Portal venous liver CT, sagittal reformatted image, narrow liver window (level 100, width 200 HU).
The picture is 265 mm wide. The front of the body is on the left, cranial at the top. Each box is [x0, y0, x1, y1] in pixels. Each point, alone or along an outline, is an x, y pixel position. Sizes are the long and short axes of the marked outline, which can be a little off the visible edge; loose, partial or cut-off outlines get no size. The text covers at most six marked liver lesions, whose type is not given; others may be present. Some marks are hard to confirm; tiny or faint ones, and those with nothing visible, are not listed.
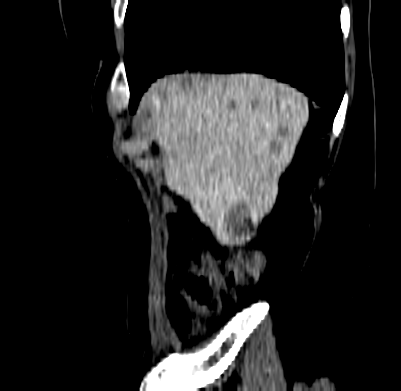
{"findings": "At least five marked liver lesions are seen on this plane. (1) Hypoattenuating lesion in the right lobe, at (238, 222). This plane passes near its edge. (2) Hypoattenuating focal lesion, in the right hepatic lobe, abutting the liver capsule, at (186, 81). This plane passes near its edge. (3) 10 by 8 mm hypoattenuating focal lesion in the right liver lobe, outline 270,141 280,141 281,149 279,150 279,154 271,154. (4) Hypoattenuating lesion, 8 mm, in the right hepatic lobe, outline 278,127 287,127 287,135 278,135. (5) Hypoattenuating lesion, 7 by 4 mm, in the right hepatic lobe, outline 229,100 233,100 234,108 228,108. Lesions 4 and 5 are too small to characterize.", "appearance": "Lesion 1 is hypoattenuating to the liver parenchyma by about 50 HU (75 versus 125 HU). It shows heterogeneous contrast enhancement, from about 45 to 95 HU.", "impression": "Multiple liver lesions in the right lobe. All are hypoattenuating to the liver."}